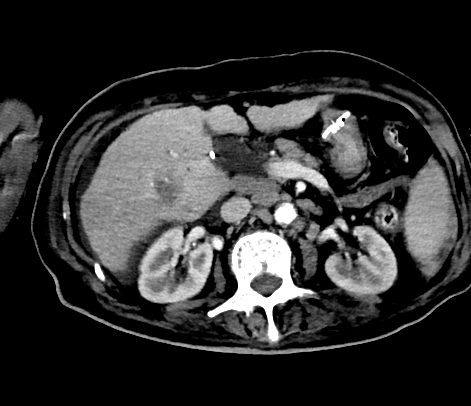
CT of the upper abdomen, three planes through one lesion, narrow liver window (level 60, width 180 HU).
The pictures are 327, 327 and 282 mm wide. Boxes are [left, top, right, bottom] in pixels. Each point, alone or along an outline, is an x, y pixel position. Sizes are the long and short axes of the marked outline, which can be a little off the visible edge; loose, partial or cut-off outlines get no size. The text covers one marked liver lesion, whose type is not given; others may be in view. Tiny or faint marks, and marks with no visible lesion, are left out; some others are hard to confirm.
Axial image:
There is a round hypoattenuating focal lesion in the right lobe, measuring about 21 x 19 mm. Its attenuation is about 50 HU; the adjacent liver is about 80 HU. Its edge follows 165,175 176,177 180,180 182,185 179,197 171,204 164,203 160,199 155,189 155,179.
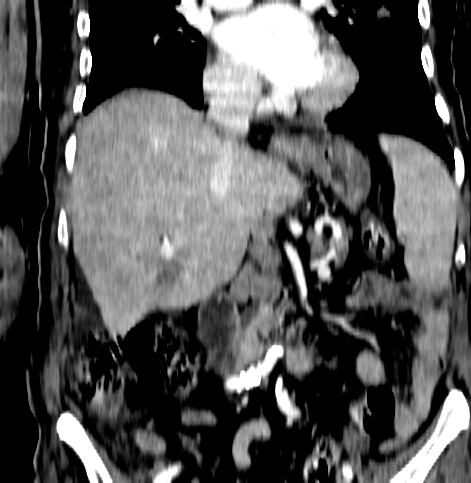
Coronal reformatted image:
23 x 19 mm. Its outline runs through 171,260 176,260 176,262 181,263 181,266 183,267 181,284 179,287 158,287 155,280 156,274 158,273 160,267 164,266 164,263 170,263.
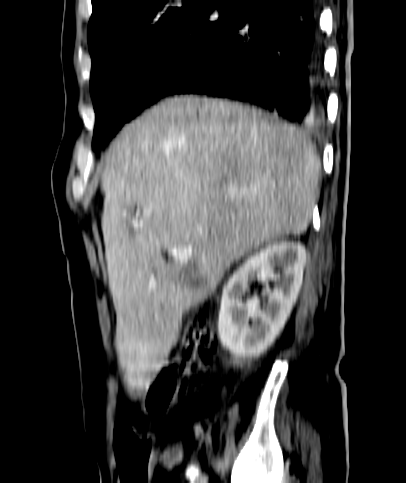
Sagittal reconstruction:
22 x 20 mm. Outline: 189,260 191,260 192,263 197,263 200,273 204,278 203,287 181,287 181,285 178,284 178,281 175,280 176,270 178,270 179,267 183,267 184,263 188,263.
Impression: The lesion spans 20 mm transverse, 21 mm anteroposterior and 20 mm craniocaudal, volume about 4.1 mL.